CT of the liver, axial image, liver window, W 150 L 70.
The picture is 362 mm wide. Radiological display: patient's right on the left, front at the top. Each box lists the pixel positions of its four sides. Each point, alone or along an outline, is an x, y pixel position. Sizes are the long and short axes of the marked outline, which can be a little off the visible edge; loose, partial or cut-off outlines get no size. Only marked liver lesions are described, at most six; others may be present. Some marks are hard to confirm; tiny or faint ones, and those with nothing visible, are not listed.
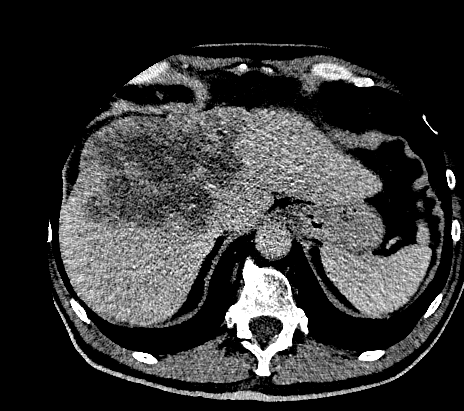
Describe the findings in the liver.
Hypoattenuating lesion in the liver, about 14.6 x 10.5 cm.
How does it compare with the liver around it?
It measures about 45 HU against about 75 HU in the liver around it.
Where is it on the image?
It lies within left=82, top=112, right=244, bottom=234.